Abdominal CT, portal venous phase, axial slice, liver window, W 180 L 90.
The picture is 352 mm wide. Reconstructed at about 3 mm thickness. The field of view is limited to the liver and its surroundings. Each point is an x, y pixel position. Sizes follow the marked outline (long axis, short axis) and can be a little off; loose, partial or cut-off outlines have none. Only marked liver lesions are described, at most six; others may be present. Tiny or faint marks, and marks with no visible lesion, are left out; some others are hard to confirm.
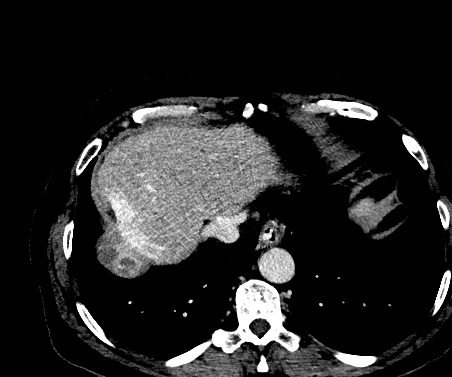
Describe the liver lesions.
A hypoattenuating lesion is seen in the right lobe, posteriorly, abutting the liver capsule; it measures about 33 x 16 mm on this slice.
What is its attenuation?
It measures about 65 HU against about 95 HU in the liver around it.